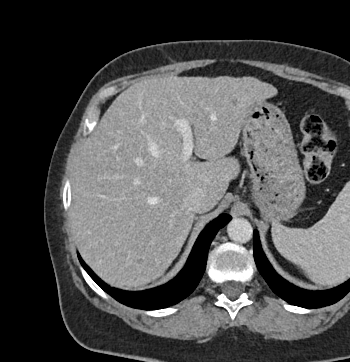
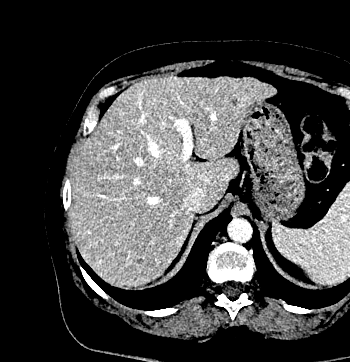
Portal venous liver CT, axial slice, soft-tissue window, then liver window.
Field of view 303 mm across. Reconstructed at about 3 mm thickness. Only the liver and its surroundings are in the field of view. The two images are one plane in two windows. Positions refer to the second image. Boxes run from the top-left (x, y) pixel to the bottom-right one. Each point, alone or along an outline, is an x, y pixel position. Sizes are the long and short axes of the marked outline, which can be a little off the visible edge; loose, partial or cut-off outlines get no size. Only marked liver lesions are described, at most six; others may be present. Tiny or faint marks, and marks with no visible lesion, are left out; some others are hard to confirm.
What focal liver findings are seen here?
There is a hypoattenuating focal lesion in the left liver lobe. This slice passes near its lower end.
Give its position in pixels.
It lies at (234, 101).